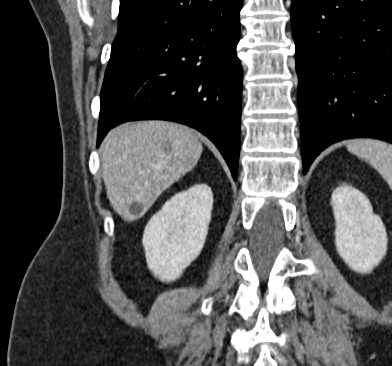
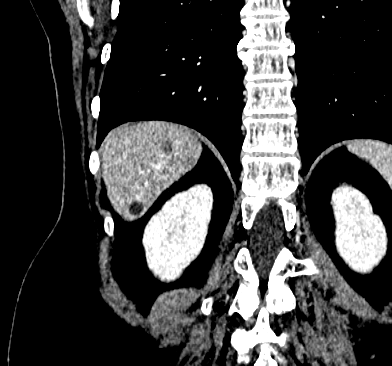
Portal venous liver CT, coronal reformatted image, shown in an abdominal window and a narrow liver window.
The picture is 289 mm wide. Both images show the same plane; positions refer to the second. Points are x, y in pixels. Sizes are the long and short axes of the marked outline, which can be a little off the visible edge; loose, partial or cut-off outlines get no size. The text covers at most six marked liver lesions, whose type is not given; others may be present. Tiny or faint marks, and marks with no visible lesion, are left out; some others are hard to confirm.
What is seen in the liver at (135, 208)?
Rounded hypoattenuating focal lesion in the right lobe, about 1.1 x 1.0 cm. Its attenuation is about 10 HU; the adjacent liver is about 95 HU. It is well circumscribed.
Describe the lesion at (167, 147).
Hypoattenuating focal lesion in the right hepatic lobe, about 0.9 cm. It is too small to characterize.